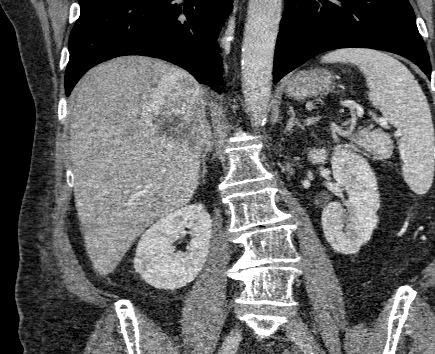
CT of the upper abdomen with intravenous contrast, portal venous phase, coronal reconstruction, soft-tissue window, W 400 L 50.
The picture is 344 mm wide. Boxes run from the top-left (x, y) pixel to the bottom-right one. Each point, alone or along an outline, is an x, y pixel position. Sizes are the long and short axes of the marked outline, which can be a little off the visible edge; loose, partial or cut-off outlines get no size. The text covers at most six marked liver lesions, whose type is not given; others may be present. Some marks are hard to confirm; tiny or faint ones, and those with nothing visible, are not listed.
FINDINGS: This plane shows at least two marked liver lesions. (1) Lobulated lesion with heterogeneous enhancement, mainly in the right lobe, at (178, 122). (2) Hypoattenuating lesion in the right liver lobe, at (92, 226). Lesion 1 enhances only in part, measuring from about 10 to 135 HU. It may consist of adjoining lesions.
Summary: Multiple liver lesions in the right lobe.